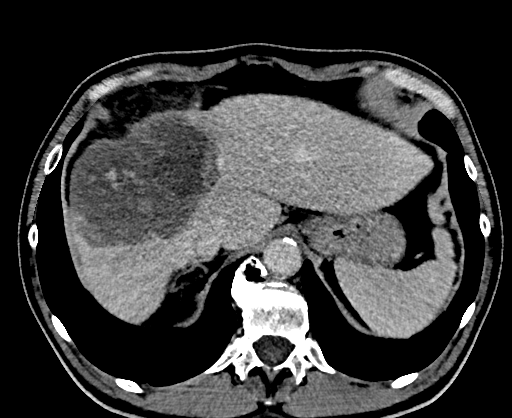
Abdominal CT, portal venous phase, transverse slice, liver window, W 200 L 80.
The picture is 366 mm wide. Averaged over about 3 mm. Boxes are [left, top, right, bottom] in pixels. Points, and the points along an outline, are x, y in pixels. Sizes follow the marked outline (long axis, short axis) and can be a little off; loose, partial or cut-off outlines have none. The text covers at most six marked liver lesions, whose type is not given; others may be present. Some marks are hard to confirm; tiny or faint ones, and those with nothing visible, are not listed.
FINDINGS: There is an ovoid poorly enhancing, hypoattenuating mass mainly in the right lobe, measuring about 117 by 87 mm. It is hypoattenuating to the liver parenchyma by about 45 HU (45 versus 90 HU). Its bounding box is [70, 113, 217, 246].
Impression: Ovoid poorly enhancing, hypoattenuating mass, 11.7 cm, mainly in the right lobe.